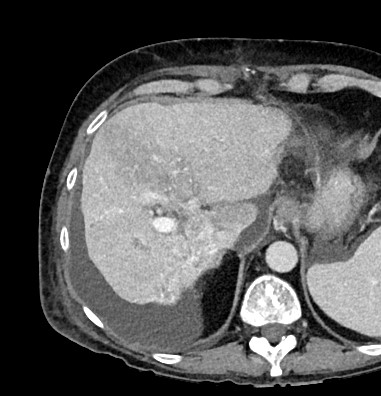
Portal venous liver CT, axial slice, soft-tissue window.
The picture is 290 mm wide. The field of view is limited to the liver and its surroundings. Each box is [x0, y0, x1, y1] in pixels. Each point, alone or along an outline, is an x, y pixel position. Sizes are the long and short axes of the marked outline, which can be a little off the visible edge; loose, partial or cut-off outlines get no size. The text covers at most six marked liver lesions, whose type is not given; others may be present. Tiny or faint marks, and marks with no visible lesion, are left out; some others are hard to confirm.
At least two marked liver lesions are seen on this slice. (1) Large hypoattenuating lesion, mostly in the right hepatic lobe, at (136, 163). (2) Hypoattenuating focal lesion in the right hepatic lobe, at (136, 242). Lesion 1's attenuation is about 100 HU; the adjacent liver is about 120 HU.